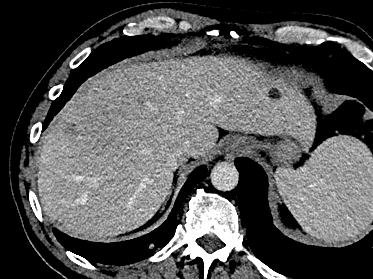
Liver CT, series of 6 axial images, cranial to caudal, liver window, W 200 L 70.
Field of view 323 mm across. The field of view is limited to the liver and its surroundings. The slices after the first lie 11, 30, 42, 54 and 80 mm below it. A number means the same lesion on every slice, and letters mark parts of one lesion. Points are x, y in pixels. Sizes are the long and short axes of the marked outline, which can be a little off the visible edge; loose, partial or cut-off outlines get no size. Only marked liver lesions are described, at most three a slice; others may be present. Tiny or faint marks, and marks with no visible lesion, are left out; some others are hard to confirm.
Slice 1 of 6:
Two marked liver lesions are seen on this slice. (1) 12 by 10 mm rounded hypoattenuating lesion in the left hepatic lobe, at (274, 94). (2) Round hypoattenuating focal lesion, 10 by 9 mm, in the right lobe, at (71, 128). Lesion 1 is hypoattenuating to the liver parenchyma by about 75 HU (5 versus 80 HU). It is well circumscribed.
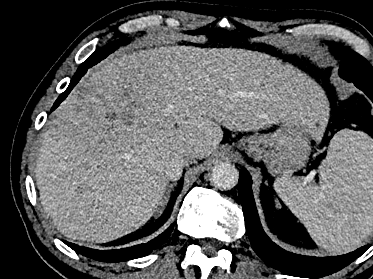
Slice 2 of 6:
This slice shows at least three marked liver lesions. (3) Mildly hypoattenuating lesion, in the right lobe, toward the front, at (83, 92). It is larger on the slices below. (4) Hypoattenuating lesion, 13 by 11 mm, in the right lobe, at (127, 117). (5) Rounded hypoattenuating focal lesion, 10 by 8 mm, in the right liver lobe, at (111, 115). Lesion 3 measures about 65 HU against about 80 HU in the liver around it.
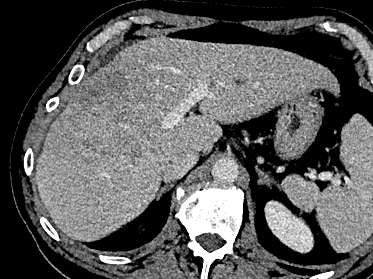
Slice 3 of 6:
This slice shows at least two marked liver lesions. (3) Slightly hypoattenuating mass lesion, mostly in the right hepatic lobe, at (101, 87). (6) Hypoattenuating lesion in the left liver lobe, at (239, 82). This slice passes near its upper end. Lesion 3 measures about 65 HU against about 75 HU in the liver around it.
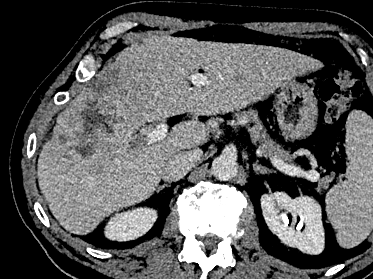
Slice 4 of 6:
At least two marked liver lesions are seen on this slice. (3) Large hypoattenuating mass in the right liver lobe, at (96, 118). (7) 17 by 14 mm hypoattenuating lesion in the right lobe, at (139, 140). Lesion 3 is hypoattenuating to the liver parenchyma by about 25 HU (55 versus 80 HU). Its outline is notched, as when neighboring lesions touch.
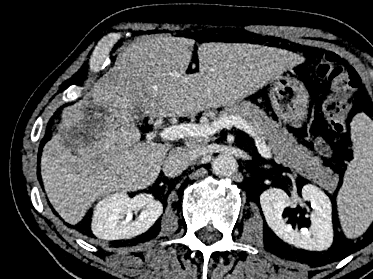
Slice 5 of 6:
(3) There is a hypoattenuating mass lesion in the right hepatic lobe. It is hypoattenuating to the liver parenchyma by about 30 HU (55 versus 85 HU). Position: (97, 122).
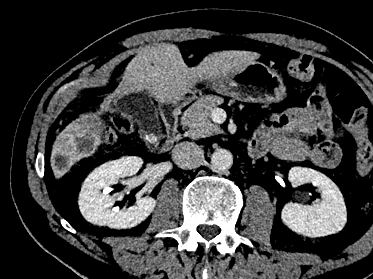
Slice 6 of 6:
This slice shows at least two marked liver lesions. (3) Ovoid hypoattenuating lesion in the right lobe, abutting the liver capsule, at (88, 128). It is larger on the slices above. (8) 14 by 13 mm rounded hypoattenuating lesion in the right lobe, at (61, 162). Lesion 3 measures about 60 HU against about 85 HU in the liver around it.
IMPRESSION: More than 15 liver lesions are marked in the scan in both lobes.